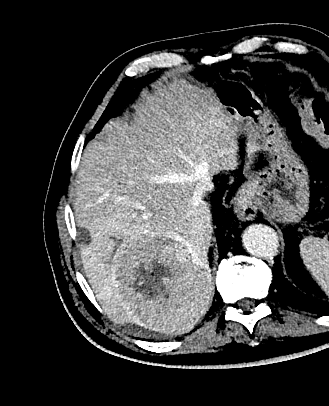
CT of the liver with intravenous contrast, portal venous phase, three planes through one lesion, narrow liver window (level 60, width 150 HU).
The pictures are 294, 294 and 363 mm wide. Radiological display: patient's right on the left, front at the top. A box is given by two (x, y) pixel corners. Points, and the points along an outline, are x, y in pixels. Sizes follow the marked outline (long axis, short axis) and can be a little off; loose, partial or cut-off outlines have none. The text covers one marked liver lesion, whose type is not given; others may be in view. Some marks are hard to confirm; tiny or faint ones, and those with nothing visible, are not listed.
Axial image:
This slice shows an oval mildly hypoattenuating lesion in the right hepatic lobe, about 9.4 x 7.2 cm. It measures about 80 HU against about 90 HU in the liver around it. Outline: (145, 236) (170, 238) (179, 243) (184, 247) (191, 262) (195, 266) (202, 269) (211, 280) (212, 296) (206, 310) (195, 323) (185, 330) (166, 331) (140, 321) (134, 315) (131, 306) (122, 295) (120, 285) (116, 278) (118, 255) (127, 243).
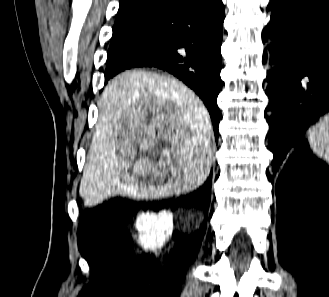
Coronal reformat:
Location on the image: (160, 155).
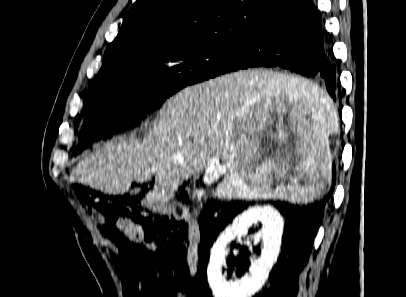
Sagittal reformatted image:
Position: (278, 151).
Conclusion: Oval mildly hypoattenuating lesion in the right hepatic lobe.